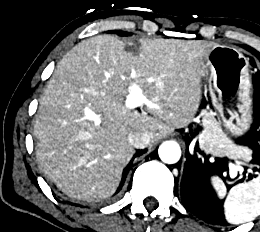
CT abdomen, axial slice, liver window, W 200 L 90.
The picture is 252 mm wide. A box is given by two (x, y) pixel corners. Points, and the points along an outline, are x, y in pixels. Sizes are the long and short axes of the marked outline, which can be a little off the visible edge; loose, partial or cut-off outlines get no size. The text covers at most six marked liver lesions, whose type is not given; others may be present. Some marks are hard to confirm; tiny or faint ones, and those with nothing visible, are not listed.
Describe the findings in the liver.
Rounded hypoattenuating focal lesion in the left lobe, about 1.8 x 1.6 cm.
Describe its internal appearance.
Its attenuation is about 65 HU; the adjacent liver is about 125 HU. It is well circumscribed.
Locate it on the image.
Location on the image: (125, 38)-(140, 55).